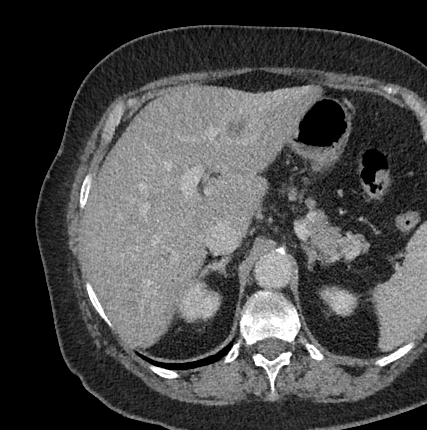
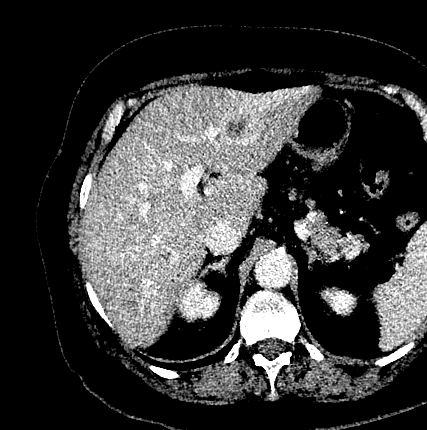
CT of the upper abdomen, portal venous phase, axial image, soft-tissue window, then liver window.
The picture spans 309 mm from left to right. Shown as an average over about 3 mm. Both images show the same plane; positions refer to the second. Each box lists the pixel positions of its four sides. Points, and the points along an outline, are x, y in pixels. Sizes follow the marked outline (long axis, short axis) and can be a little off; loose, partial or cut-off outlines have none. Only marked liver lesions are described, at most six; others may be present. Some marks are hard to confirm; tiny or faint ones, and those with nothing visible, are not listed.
FINDINGS: There is a hypoattenuating, poorly enhancing lesion in the left lobe, measuring about 16 by 13 mm. It measures about 35 HU against about 80 HU in the liver around it. Its bounding box is left=227, top=119, right=245, bottom=137.
IMPRESSION: Hypoattenuating, poorly enhancing lesion in the left lobe, up to 1.6 cm here.